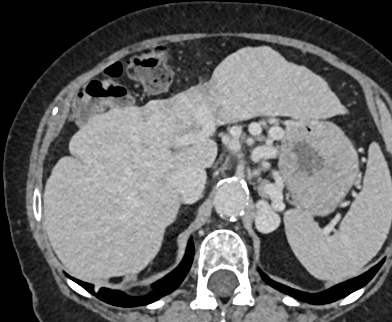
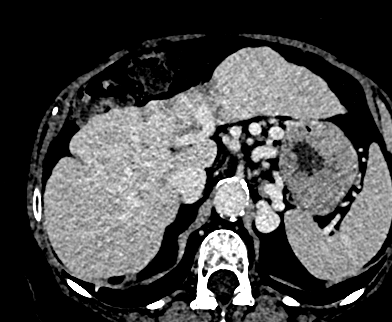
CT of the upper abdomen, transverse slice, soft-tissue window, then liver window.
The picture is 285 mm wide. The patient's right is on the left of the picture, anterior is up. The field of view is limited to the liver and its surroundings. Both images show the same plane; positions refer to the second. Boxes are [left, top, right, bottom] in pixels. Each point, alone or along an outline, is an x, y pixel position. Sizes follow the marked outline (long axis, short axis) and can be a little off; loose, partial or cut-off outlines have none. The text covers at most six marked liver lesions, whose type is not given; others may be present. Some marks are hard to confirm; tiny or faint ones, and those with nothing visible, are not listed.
This slice shows a hypoattenuating lesion in the left lobe. Its attenuation is about 90 HU; the adjacent liver is about 120 HU. Position: (208, 91).